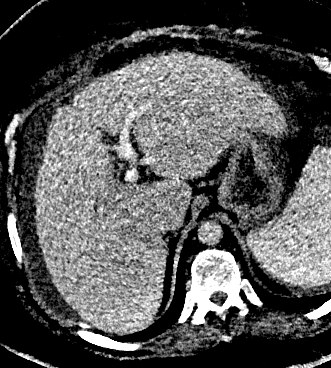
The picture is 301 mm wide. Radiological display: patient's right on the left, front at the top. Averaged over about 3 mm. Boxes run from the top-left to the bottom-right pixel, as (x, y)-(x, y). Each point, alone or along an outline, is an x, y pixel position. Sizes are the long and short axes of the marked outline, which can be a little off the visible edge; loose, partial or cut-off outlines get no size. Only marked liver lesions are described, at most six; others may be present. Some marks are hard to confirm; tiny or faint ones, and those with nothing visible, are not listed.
Abdominal CT, axial image, narrow liver window (level 60, width 150 HU).
- Findings: No focal liver lesion is marked on this slice.